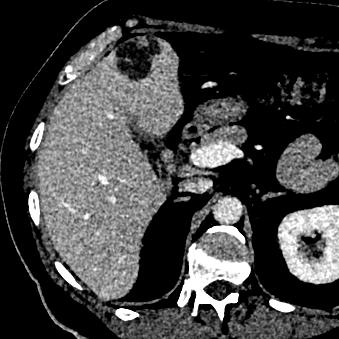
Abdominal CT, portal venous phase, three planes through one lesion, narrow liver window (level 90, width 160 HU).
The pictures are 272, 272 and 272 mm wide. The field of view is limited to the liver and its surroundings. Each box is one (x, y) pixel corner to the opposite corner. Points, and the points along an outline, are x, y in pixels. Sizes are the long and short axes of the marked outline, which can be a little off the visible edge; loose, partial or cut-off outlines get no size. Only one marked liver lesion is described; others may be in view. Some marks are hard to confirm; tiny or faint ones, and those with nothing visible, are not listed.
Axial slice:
A hypoattenuating lesion is seen in the liver; it measures about 42 x 33 mm on this slice. It is hypoattenuating to the liver parenchyma by about 80 HU (20 versus 100 HU). Location on the image: (115, 36) to (159, 79).
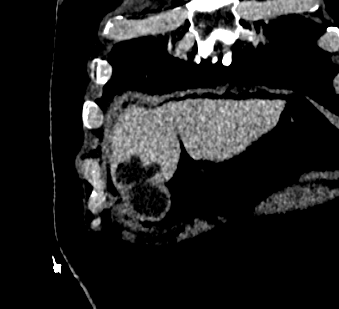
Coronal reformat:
36 x 27 mm overall. It lies within (115, 154) to (158, 186).
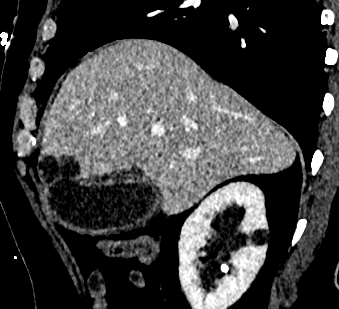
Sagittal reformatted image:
It lies at (64, 174).
IMPRESSION: Hypoattenuating lesion in the liver.